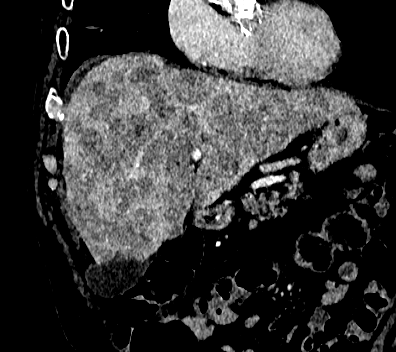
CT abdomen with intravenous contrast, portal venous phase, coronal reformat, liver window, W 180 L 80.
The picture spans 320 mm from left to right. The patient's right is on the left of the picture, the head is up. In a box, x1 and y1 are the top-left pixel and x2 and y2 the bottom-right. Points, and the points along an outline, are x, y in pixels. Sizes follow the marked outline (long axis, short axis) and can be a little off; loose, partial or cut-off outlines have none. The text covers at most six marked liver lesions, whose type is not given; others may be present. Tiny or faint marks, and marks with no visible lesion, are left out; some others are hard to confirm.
FINDINGS: This plane shows at least six marked areas, which belong to at least two liver lesions. (1a) Large hypoattenuating part mostly in the right hepatic lobe, at (129, 233). (1b) Large faintly hypoattenuating part, in the left lobe, at (255, 131). (1c) Hypoattenuating part in the liver, at (178, 195). (1d) Lobulated hypoattenuating part, in the right liver lobe, at (103, 110). (1e) Hypoattenuating, poorly enhancing part, in the liver, at (188, 77). (2) Round hypoattenuating lesion, 1.0 x 0.9 cm, in the right liver lobe, within x1=112 y1=72 x2=123 y2=83. Part 1a's attenuation is about 70 HU; the adjacent liver is about 95 HU. Its outline is notched, as when neighboring lesions touch.
Impression: Multiple liver lesions in both lobes. All are hypoattenuating to the liver.